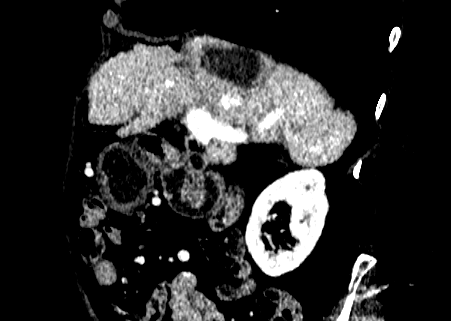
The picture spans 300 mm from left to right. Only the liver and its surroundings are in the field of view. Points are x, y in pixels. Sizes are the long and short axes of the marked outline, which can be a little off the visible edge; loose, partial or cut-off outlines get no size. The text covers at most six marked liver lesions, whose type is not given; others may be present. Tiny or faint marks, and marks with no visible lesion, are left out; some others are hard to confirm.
CT abdomen with intravenous contrast, portal venous phase, sagittal reconstruction, narrow liver window (level 120, width 180 HU).
FINDINGS: Ovoid poorly enhancing, hypoattenuating mass in the right hepatic lobe, subcapsular, about 4.2 x 2.7 cm. It measures about 50 HU against about 140 HU in the liver around it. It is well defined.
IMPRESSION: Ovoid poorly enhancing, hypoattenuating mass, 4.2 cm, in the right hepatic lobe.